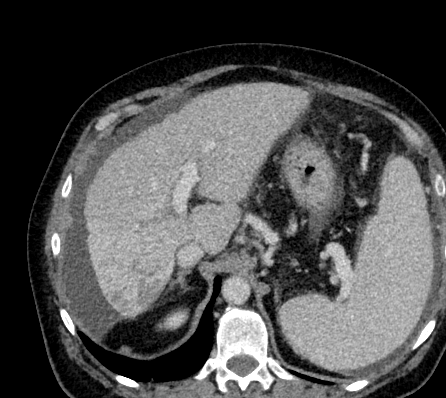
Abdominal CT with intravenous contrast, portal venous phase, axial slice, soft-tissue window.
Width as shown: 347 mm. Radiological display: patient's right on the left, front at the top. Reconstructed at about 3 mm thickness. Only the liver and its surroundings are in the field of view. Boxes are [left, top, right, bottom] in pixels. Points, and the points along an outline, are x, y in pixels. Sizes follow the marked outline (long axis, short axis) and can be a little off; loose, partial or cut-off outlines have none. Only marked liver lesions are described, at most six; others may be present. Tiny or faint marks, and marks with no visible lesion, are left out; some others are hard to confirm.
- Findings: Heterogeneously enhancing mass in the right lobe, toward the back.
- Appearance: It ranges from about 70 to 135 HU.
- Position: (130, 288).
- Impression: Heterogeneously enhancing mass in the right lobe on this slice.